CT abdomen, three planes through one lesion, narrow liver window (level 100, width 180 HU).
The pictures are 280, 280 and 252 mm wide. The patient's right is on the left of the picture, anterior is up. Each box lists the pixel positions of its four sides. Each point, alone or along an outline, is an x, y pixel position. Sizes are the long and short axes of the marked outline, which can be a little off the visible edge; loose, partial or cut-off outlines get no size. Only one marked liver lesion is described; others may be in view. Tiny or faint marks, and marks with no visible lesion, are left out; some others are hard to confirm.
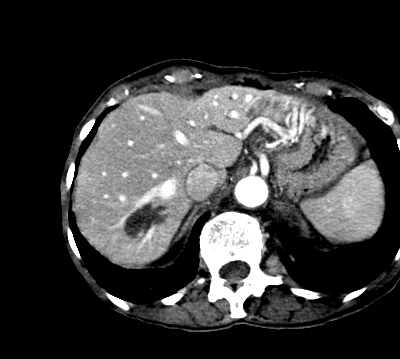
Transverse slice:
Oval hypoattenuating lesion in the right lobe, about 3.1 x 1.8 cm. Its attenuation is about 50 HU; the adjacent liver is about 125 HU. Position: left=124, top=205, right=164, bottom=236.
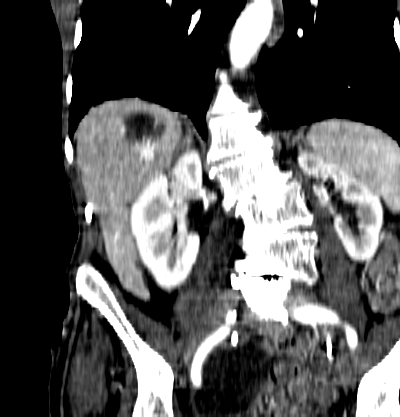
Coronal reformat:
2.9 x 2.4 cm. Position: left=124, top=111, right=163, bottom=142.
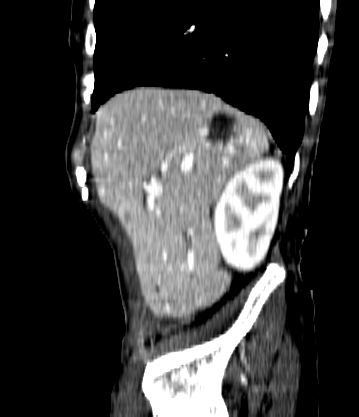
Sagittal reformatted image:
2.6 x 2.1 cm. Its bounding box is left=208, top=111, right=236, bottom=142.
IMPRESSION: The lesion has a longest axial diameter of 31 mm over all slices, spans 22 mm from top to bottom and holds about 6.6 mL.